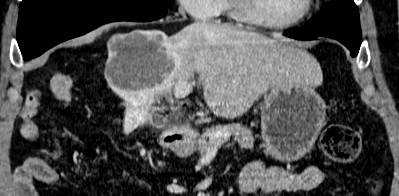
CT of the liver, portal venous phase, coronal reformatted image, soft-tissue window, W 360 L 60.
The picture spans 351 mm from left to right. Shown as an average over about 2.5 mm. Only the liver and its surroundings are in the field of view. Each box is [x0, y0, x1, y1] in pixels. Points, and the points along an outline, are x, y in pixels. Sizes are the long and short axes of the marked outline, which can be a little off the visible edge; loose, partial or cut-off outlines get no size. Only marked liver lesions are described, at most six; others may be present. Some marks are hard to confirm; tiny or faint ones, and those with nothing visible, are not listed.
There is a poorly enhancing, hypoattenuating lesion in the liver, subcapsular, measuring about 64 x 57 mm. It measures about 40 HU against about 110 HU in the liver around it. Its edge follows 134,32 160,35 160,43 164,48 165,54 173,61 173,67 160,83 153,86 152,91 136,91 136,95 120,95 120,89 110,82 106,74 106,67 111,57 110,42 118,36.